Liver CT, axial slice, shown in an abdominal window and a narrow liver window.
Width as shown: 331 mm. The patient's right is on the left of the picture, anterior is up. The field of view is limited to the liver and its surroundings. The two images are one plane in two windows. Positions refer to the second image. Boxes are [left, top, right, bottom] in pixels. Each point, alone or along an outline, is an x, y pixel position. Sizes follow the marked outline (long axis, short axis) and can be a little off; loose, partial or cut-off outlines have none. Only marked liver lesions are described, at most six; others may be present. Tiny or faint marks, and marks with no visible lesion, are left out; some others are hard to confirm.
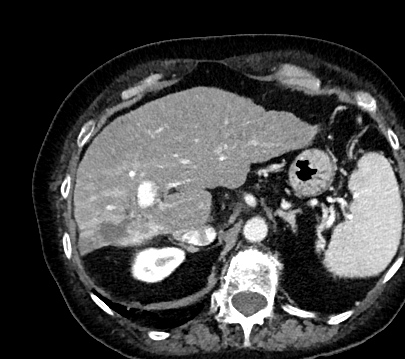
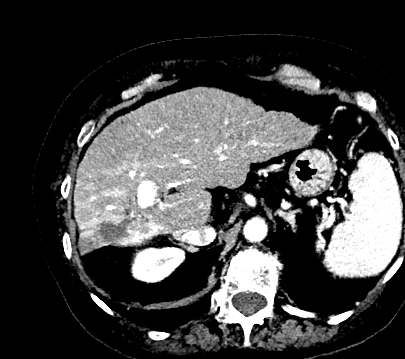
FINDINGS: Hypoattenuating lesion in the right lobe, about 22 by 13 mm. It is hypoattenuating to the liver parenchyma by about 55 HU (40 versus 95 HU). Its edge follows 121,223 124,223 126,225 126,228 124,230 125,237 123,239 114,239 111,237 105,237 100,232 101,227 104,224 110,224 116,229 118,229.
Conclusion: Hypoattenuating lesion, 2.2 cm, in the right lobe.